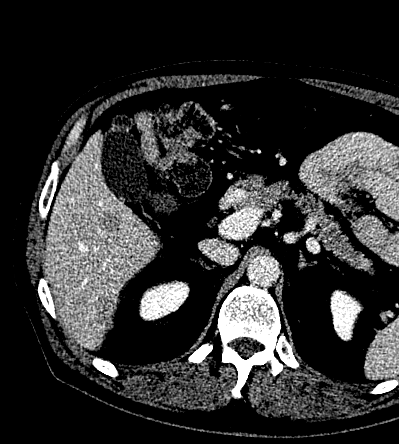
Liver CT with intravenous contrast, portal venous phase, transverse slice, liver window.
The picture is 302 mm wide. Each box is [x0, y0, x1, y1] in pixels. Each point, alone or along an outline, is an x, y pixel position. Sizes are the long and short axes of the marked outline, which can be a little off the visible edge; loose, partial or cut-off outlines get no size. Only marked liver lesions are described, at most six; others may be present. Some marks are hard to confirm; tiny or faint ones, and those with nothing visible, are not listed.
On this image: At least two marked liver lesions are seen on this slice. (1) 23 x 16 mm ovoid slightly hypoattenuating focal lesion in the right hepatic lobe, subcapsular, outline 102,296 111,296 116,300 116,306 111,321 107,325 102,324 97,320 96,303 98,299. (2) 16 x 14 mm rounded hypoattenuating lesion in the right hepatic lobe, outline 107,212 119,216 120,224 116,230 108,231 101,226 100,218 104,213. Lesion 1 measures about 80 HU against about 95 HU in the liver around it.
Impression: Multiple liver lesions in the right lobe, up to 2.3 cm here.